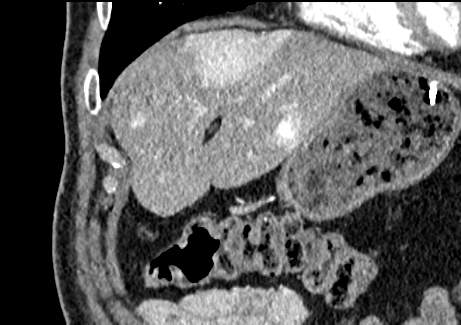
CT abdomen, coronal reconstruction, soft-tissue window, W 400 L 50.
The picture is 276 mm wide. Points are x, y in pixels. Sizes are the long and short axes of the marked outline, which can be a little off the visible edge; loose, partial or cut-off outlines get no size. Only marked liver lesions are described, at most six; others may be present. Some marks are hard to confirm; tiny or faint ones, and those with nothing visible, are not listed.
This plane shows two marked liver lesions. (1) 64 by 32 mm hyperattenuating lesion mostly in the left hepatic lobe, abutting the liver capsule, at (225, 55). (2) Markedly hyperattenuating lesion in the left hepatic lobe, at (287, 130). Lesion 1 measures about 170 HU against about 90 HU in the liver around it. It is heterogeneous, ranging from about 135 to 205 HU.